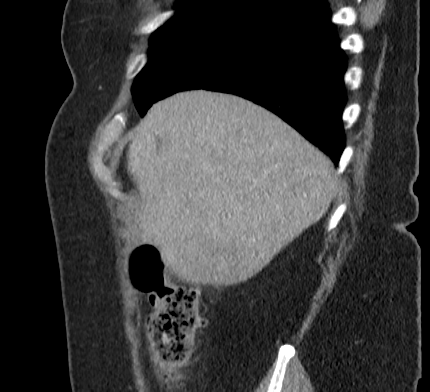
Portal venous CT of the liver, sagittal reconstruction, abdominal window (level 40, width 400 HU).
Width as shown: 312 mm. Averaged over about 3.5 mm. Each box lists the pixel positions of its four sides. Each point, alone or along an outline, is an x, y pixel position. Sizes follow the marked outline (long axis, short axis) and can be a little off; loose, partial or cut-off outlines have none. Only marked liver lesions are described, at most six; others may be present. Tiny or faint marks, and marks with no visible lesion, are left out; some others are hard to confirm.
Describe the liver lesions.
This plane shows a hypoattenuating lesion in the right liver lobe.
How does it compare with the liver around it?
It measures about 60 HU against about 80 HU in the liver around it.
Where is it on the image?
It lies at (162, 141).